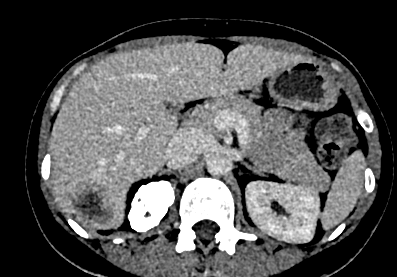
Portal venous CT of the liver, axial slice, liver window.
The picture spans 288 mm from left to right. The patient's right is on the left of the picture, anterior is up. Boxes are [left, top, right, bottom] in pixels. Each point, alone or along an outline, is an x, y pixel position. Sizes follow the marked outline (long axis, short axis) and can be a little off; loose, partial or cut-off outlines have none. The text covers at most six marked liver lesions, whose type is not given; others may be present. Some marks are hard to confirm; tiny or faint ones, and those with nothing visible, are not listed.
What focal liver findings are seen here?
Hypoattenuating mass in the right hepatic lobe, toward the back, about 3.3 x 2.7 cm.
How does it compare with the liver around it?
It is hypoattenuating to the liver parenchyma by about 40 HU (55 versus 95 HU). It enhances only in part, measuring from about 20 to 85 HU.
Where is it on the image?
Its bounding box is [70, 185, 114, 224].